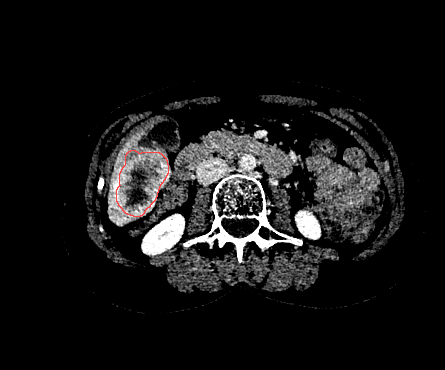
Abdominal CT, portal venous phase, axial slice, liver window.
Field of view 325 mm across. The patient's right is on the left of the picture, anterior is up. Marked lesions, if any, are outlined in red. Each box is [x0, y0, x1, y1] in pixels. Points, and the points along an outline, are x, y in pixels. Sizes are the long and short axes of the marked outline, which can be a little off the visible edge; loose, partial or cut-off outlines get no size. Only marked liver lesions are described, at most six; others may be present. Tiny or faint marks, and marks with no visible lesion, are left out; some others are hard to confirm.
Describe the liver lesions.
Oval faintly hypoattenuating lesion in the right liver lobe, about 50 by 32 mm.
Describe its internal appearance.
Its attenuation is about 95 HU; the adjacent liver is about 110 HU. It is partially enhancing, ranging from about 30 to 140 HU.